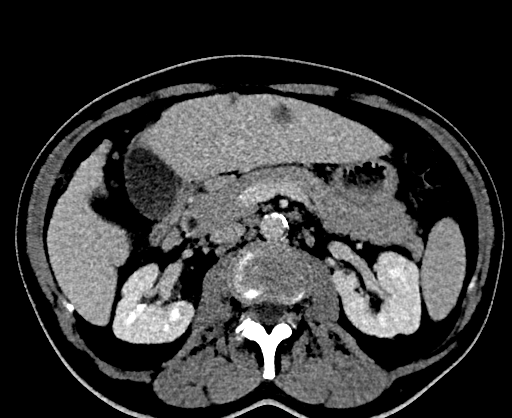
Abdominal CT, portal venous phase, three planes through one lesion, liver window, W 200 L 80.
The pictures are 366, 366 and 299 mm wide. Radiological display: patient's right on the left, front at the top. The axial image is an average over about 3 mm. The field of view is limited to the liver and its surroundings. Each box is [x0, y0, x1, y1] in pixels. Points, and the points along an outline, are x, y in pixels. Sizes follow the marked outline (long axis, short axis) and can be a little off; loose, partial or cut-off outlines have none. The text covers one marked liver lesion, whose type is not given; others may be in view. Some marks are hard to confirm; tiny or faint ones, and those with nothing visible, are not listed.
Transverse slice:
Rounded hypoattenuating, poorly enhancing focal lesion in the left lobe, about 16 by 15 mm. It measures about 55 HU against about 100 HU in the liver around it. Outline: 280,103 286,105 293,114 291,121 284,125 274,121 271,113 272,109.
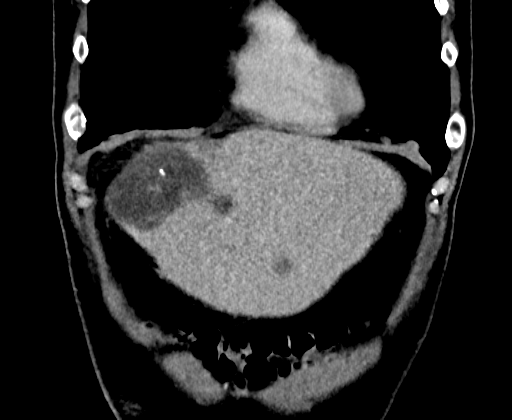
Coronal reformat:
14 by 13 mm. Outline: 279,257 285,257 291,263 291,268 287,273 284,273 283,275 277,273 274,269 275,260.
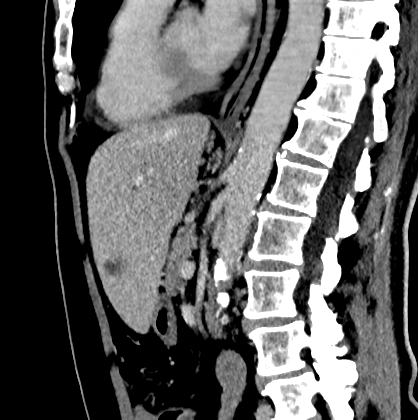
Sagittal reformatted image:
16 by 14 mm. Its edge follows 111,257 121,257 124,260 125,266 120,275 108,275 105,272 103,266 104,263.
Impression: The lesion spans 16 mm transverse, 16 mm anteroposterior and 14 mm craniocaudal, volume about 1.8 mL.